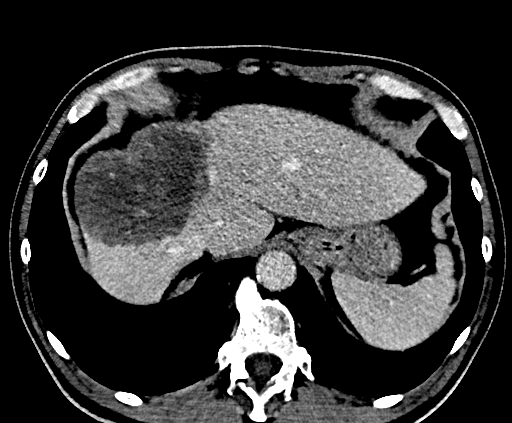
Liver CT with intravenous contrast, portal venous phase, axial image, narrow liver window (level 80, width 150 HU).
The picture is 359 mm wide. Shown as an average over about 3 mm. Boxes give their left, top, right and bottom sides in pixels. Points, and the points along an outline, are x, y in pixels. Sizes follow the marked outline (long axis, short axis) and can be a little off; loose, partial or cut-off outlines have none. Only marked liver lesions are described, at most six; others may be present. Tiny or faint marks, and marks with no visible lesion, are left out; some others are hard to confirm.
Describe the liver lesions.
This slice shows an oval poorly enhancing, hypoattenuating lesion mainly in the right lobe, about 10.7 x 7.3 cm.
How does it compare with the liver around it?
It is hypoattenuating to the liver parenchyma by about 50 HU (45 versus 95 HU).
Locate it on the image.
Location on the image: left=75, top=125, right=208, bottom=246.